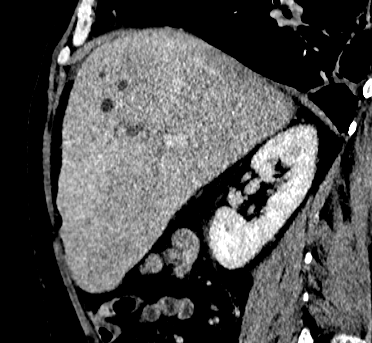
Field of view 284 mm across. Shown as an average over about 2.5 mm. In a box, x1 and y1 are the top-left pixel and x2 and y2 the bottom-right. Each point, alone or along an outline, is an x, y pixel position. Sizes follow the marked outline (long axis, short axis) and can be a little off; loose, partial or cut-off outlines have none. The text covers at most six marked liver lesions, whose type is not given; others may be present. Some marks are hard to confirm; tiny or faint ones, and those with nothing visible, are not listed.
CT of the liver, sagittal reformat, narrow liver window (level 50, width 160 HU).
- Findings: This plane shows three marked liver lesions. (1) Hypoattenuating lesion, 12 by 10 mm, in the left lobe, outline 106,98 109,98 112,101 113,106 112,109 108,110 107,112 104,112 101,108 101,103. (2) Hypoattenuating focal lesion, in the left liver lobe, at (122, 84). Only its margin lies in this plane. (3) Hypoattenuating lesion, 4 mm, in the left lobe, within x1=100 y1=72 x2=103 y2=76. Lesion 3 is too small to characterize.
- Appearance: Lesion 1 is hypoattenuating to the liver parenchyma by about 65 HU (5 versus 70 HU). It is well circumscribed.
- Impression: Multiple liver lesions in the left lobe, up to 1.2 cm here. All are hypoattenuating to the liver.